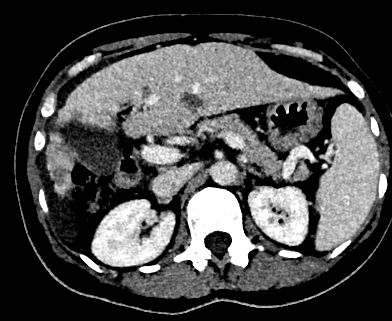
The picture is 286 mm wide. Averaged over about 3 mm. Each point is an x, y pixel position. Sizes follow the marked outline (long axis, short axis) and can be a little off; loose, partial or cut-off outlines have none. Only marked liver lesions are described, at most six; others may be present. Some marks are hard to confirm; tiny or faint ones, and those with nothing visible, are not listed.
Portal venous liver CT, axial slice, liver window.
Findings: Three focal liver lesions are marked on this slice. (1) Faintly hypoattenuating mass lesion in the right hepatic lobe, subcapsular, at (58, 167). This slice passes near its lower end. (2) Ovoid poorly enhancing, hypoattenuating lesion, 17 by 13 mm, in the liver, at (192, 102). (3) Hypoattenuating lesion, 8 by 6 mm, in the liver, at (146, 91). Lesion 3 is too small to characterize. Lesion 1 measures about 85 HU against about 100 HU in the liver around it.
Impression: Multiple liver lesions. All are hypoattenuating to the liver.